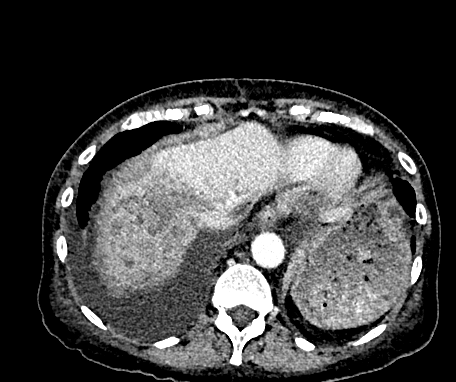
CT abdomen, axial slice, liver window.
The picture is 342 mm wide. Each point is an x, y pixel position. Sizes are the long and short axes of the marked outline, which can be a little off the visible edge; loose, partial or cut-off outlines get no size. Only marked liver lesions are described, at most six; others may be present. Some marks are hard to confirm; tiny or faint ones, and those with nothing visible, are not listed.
{"findings": "A large almost isoattenuating mass lesion is seen mainly in the right lobe.", "appearance": "It measures about 55 HU against about 60 HU in the liver around it.", "position": "(163, 222).", "impression": "Large almost isoattenuating mass lesion mainly in the right lobe on this slice."}